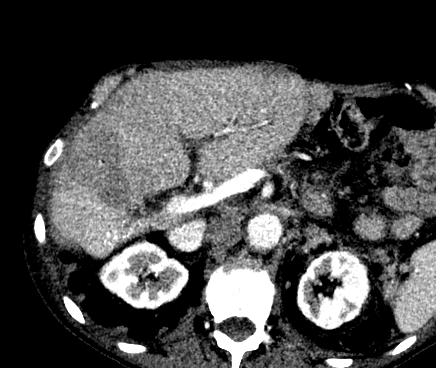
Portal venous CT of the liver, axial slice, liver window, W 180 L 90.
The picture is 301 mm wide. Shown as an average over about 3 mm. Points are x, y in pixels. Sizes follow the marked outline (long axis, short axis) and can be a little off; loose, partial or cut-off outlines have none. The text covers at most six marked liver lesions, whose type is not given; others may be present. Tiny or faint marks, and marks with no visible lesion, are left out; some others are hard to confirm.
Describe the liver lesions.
Ovoid hypoattenuating mass in the right hepatic lobe, about 57 x 42 mm.
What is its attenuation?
Its attenuation is about 85 HU; the adjacent liver is about 105 HU.